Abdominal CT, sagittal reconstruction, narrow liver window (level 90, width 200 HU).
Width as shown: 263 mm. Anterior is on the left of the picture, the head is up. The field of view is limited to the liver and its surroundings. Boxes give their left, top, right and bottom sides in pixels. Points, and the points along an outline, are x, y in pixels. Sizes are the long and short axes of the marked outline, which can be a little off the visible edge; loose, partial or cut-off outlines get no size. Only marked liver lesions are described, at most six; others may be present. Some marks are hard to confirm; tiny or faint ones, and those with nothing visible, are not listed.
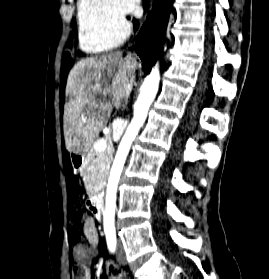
FINDINGS: There is a hypoattenuating mass lesion in the liver. It measures about 95 HU against about 120 HU in the liver around it. Position: (96, 82).
IMPRESSION: Hypoattenuating mass lesion in the liver on this plane.